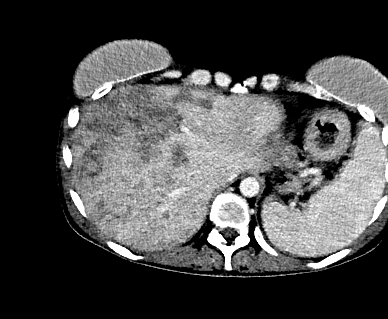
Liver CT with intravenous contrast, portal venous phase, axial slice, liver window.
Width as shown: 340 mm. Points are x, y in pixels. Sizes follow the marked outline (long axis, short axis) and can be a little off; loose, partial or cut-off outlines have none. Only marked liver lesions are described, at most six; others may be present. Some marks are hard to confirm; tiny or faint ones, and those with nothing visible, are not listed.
This slice shows at least two marked liver lesions. (1) Large hypoattenuating lesion mainly in the right lobe, at (151, 118). (2) Ovoid hypoattenuating focal lesion, 21 by 15 mm, in the liver, at (179, 158). Lesion 1 measures about 60 HU against about 85 HU in the liver around it. Its outline is notched, as when neighboring lesions touch.